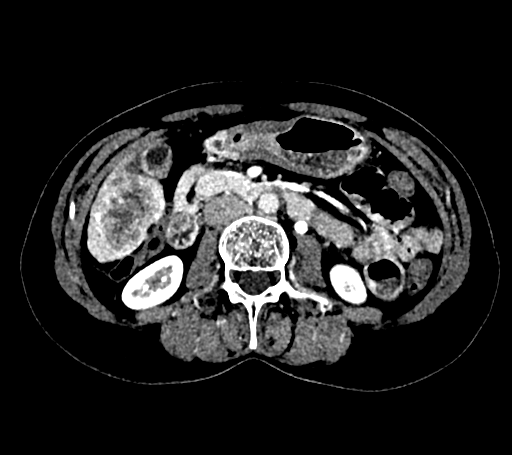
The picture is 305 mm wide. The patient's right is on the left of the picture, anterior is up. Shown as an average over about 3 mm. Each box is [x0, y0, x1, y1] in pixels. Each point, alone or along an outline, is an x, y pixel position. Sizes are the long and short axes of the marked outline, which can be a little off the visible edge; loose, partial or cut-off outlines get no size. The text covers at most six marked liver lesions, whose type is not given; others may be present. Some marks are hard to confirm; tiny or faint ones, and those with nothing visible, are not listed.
Abdominal CT with intravenous contrast, portal venous phase, transverse slice, liver window, W 180 L 80.
Findings: There is a mass lesion with heterogeneous contrast enhancement in the right lobe, measuring about 46 x 32 mm. It ranges from about 45 to 140 HU. Its bounding box is [97, 178, 160, 249].
Conclusion: Mass lesion with heterogeneous contrast enhancement in the right lobe, 4.6 cm on this slice.